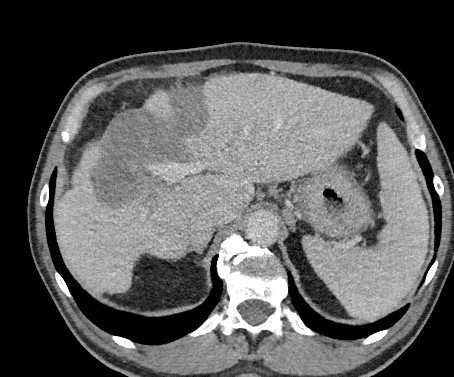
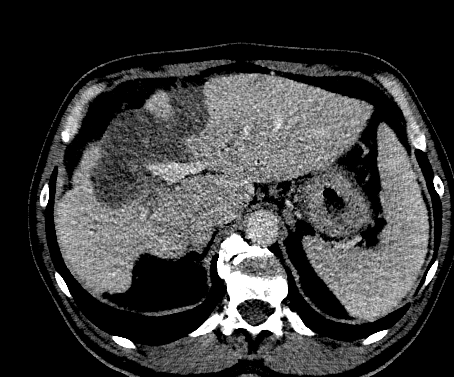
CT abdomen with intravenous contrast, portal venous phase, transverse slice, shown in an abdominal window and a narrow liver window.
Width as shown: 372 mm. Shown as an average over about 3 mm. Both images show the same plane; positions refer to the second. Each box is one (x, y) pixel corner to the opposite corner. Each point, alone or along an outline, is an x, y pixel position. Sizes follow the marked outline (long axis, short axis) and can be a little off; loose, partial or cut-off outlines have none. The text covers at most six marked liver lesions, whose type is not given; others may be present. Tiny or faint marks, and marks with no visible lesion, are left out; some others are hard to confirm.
A lobulated poorly enhancing, hypoattenuating mass is seen mostly in the right hepatic lobe; it measures about 122 x 61 mm overall on this slice. It is hypoattenuating to the liver parenchyma by about 55 HU (45 versus 100 HU). It could be a cluster of lesions or two adjacent lesions that have merged. Its outline runs through 185,89 200,93 205,119 201,128 184,139 184,159 148,166 154,198 118,208 98,200 90,175 111,124 130,111 148,111 168,119 173,114 172,98.